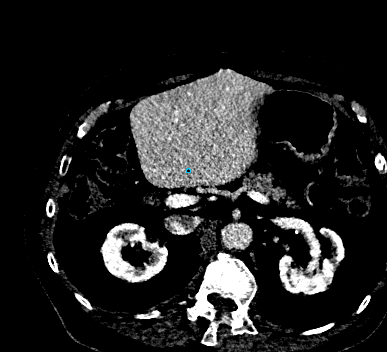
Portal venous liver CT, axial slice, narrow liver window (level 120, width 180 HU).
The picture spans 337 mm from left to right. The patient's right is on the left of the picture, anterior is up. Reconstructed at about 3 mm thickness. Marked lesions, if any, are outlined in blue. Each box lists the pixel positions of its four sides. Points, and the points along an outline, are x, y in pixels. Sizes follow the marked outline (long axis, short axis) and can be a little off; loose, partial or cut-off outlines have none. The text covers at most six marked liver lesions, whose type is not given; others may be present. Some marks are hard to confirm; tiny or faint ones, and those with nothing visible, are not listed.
This slice shows a hypoattenuating lesion in the liver, about 3 mm. It is too small to characterize.